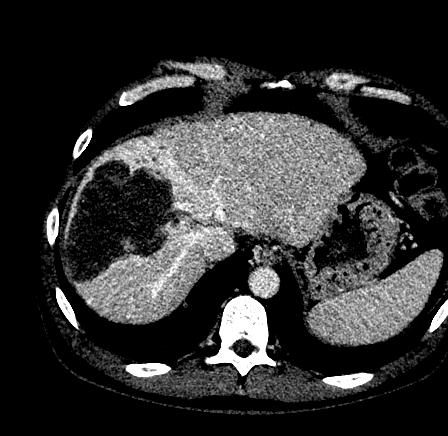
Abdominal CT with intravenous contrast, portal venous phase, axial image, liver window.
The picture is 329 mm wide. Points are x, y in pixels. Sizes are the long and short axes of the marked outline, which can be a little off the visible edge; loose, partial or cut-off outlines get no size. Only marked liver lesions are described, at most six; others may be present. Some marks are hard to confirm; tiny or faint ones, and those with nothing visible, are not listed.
There is a hypoattenuating lesion mostly in the right hepatic lobe, measuring about 10.1 x 7.4 cm. Its attenuation is about 30 HU; the adjacent liver is about 120 HU. It is well defined.